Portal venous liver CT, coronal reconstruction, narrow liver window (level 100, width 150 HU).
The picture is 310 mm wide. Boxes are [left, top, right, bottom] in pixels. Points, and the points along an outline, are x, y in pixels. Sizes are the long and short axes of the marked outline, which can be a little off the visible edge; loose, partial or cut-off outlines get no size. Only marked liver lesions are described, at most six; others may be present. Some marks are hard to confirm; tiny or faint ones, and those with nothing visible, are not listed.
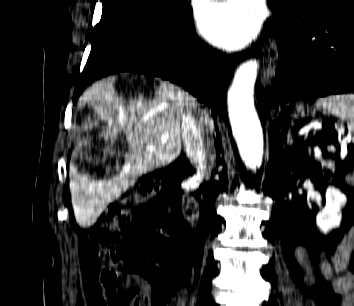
{"findings": "Two focal liver lesions are marked on this plane. (1) Hypoattenuating mass lesion, 72 by 52 mm, in the right liver lobe, outline 81,103 90,103 98,119 105,120 110,131 124,131 130,153 122,170 116,176 112,176 111,179 89,179 88,176 83,176 82,173 79,173 74,168 73,157 75,149 73,134 75,126 73,114. (2) 40 by 26 mm oval hypoattenuating lesion in the right liver lobe, outline 122,71 144,71 145,74 152,74 153,77 156,77 159,85 154,99 121,99 121,97 118,96 118,94 116,93 114,86 116,82 117,74 121,74.", "appearance": "Lesion 1 measures about 55 HU against about 120 HU in the liver around it. It is partially enhancing, ranging from about 25 to 95 HU.", "impression": "Two liver lesions in the right lobe, the largest 7.2 cm on this plane."}